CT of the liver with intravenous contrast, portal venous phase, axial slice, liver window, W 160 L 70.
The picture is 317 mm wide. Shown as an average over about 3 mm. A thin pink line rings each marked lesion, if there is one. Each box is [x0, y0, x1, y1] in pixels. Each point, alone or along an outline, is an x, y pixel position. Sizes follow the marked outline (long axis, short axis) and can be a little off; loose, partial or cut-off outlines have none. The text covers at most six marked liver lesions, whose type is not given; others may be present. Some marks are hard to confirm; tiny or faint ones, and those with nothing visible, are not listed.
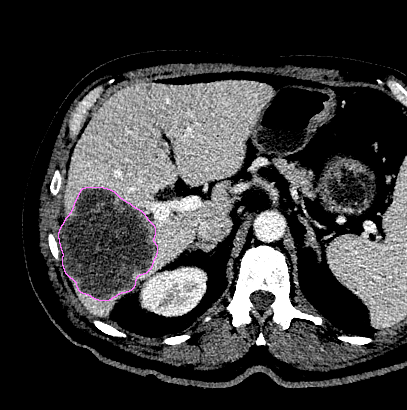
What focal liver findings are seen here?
A rounded hypoattenuating lesion is seen in the right lobe; it measures about 8.9 x 7.4 cm on this slice.
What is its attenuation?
It measures about 25 HU against about 95 HU in the liver around it.